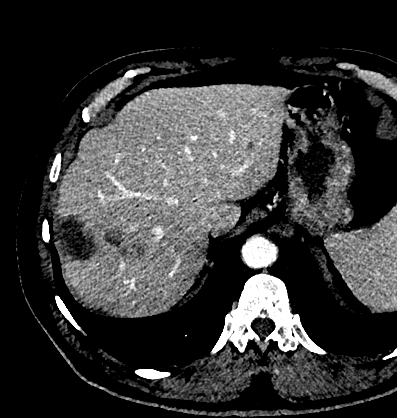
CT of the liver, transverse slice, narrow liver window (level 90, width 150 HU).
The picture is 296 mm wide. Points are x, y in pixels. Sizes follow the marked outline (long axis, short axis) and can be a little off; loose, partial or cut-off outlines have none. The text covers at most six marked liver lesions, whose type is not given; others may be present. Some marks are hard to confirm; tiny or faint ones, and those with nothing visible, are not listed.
FINDINGS: This slice shows four marked areas, which belong to three liver lesions. (1) Oval hypoattenuating lesion, in the right hepatic lobe, subcapsular, at (77, 244). This slice passes near its upper end. (2a) Hypoattenuating part in the right liver lobe, at (113, 237). It is larger on the slices above. (2b) Hypoattenuating part, in the right liver lobe, at (140, 251). This slice passes near its lower end. (3) Hypoattenuating focal lesion, 4 mm, in the left hepatic lobe, at (250, 145). At this size, lesion 3 is too small to characterize. Lesion 1 is hypoattenuating to the liver parenchyma by about 60 HU (35 versus 95 HU).
IMPRESSION: Multiple liver lesions in both lobes. All are hypoattenuating to the liver.